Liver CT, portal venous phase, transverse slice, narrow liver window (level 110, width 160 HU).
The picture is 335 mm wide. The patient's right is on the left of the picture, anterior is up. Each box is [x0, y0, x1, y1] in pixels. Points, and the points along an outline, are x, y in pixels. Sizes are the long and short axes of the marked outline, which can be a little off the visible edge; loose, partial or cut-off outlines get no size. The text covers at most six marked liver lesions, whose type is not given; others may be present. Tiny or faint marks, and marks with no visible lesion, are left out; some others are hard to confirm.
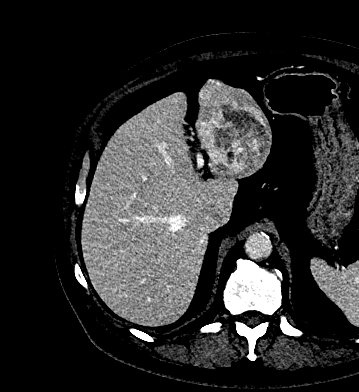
FINDINGS: One marked liver lesion appears as two separate parts on this slice. (1a) Large lobulated hypoattenuating part, in the left liver lobe, at (244, 139). (1b) Hypoattenuating part, in the left hepatic lobe, at (220, 168). Part 1a's attenuation is about 95 HU; the adjacent liver is about 120 HU. It shows heterogeneous contrast enhancement, from about 60 to 135 HU. It may consist of adjoining lesions.